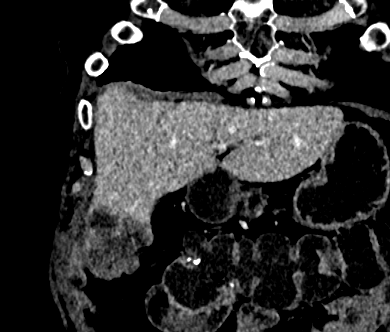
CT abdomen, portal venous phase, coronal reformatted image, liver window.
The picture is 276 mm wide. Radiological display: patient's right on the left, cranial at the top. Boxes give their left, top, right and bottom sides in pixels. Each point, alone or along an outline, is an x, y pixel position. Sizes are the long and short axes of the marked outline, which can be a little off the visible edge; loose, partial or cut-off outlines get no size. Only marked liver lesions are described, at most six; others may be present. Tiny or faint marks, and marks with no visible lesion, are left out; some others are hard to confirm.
On this image: A poorly enhancing, hypoattenuating lesion is seen mainly in the right lobe; it measures about 52 by 49 mm on this plane. It is hypoattenuating to the liver parenchyma by about 50 HU (60 versus 110 HU). Outline: (95, 208) (107, 208) (119, 216) (132, 216) (146, 226) (150, 238) (148, 244) (136, 250) (133, 265) (113, 275) (101, 275) (88, 268) (80, 255) (84, 236) (88, 231) (86, 224) (87, 216).
IMPRESSION: Poorly enhancing, hypoattenuating lesion mainly in the right lobe, 5.2 cm on this plane.